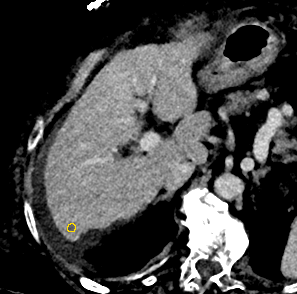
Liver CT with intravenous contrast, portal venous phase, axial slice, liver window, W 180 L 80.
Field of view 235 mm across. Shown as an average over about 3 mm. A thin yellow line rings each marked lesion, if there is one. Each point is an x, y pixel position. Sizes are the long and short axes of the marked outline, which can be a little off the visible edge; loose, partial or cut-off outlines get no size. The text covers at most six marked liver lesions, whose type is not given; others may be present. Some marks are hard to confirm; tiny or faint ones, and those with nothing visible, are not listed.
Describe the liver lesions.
There is a hypoattenuating lesion in the right hepatic lobe, measuring about 0.6 cm.